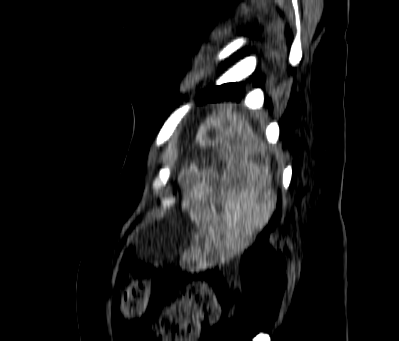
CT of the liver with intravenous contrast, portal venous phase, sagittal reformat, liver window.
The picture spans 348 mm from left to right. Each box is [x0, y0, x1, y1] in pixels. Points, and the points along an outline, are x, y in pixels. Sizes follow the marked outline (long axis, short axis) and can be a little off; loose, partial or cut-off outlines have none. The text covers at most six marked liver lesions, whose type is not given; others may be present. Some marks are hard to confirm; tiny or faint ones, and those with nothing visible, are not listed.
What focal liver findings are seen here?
This plane shows five marked areas, which belong to two liver lesions. (1a) Large hypoattenuating part, in the right hepatic lobe, at (209, 154). (1b) Faintly hypoattenuating part in the right lobe, at (213, 247). (2) Faintly hypoattenuating lesion in the right liver lobe, at (236, 184). (1c) Hypoattenuating part in the right lobe, at (254, 154). (1d) Part, in the right hepatic lobe, toward the back, at (271, 184).
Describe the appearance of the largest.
Part 1a is hypoattenuating to the liver parenchyma by about 25 HU (40 versus 65 HU). It could be a cluster of lesions or two adjacent lesions that have merged.